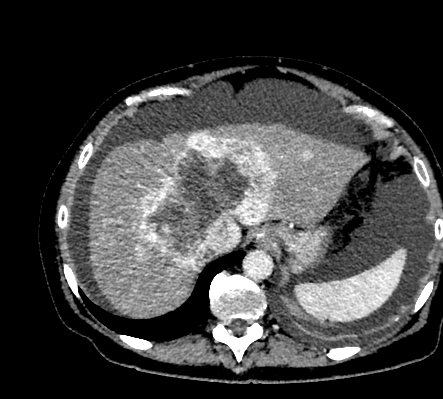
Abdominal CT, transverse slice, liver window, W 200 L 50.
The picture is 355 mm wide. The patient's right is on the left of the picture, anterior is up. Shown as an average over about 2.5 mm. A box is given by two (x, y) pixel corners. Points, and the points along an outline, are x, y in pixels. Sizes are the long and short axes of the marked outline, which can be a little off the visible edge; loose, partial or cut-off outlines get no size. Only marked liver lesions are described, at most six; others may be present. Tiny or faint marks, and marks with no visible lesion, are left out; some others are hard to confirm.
On this image: Two marked liver lesions are seen on this slice. (1) Large heterogeneous lesion in the liver, at (218, 176). (2) Hyperattenuating lesion, 9 mm, in the left liver lobe, outline (305, 150) (310, 151) (312, 154) (312, 157) (309, 160) (305, 160) (302, 158) (302, 153). Lesion 1 is heterogeneous, ranging from about 10 to 125 HU.
Summary: Multiple liver lesions.